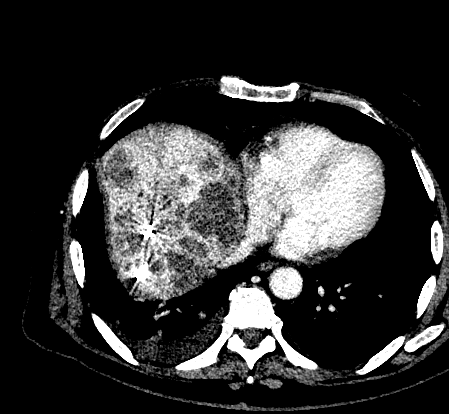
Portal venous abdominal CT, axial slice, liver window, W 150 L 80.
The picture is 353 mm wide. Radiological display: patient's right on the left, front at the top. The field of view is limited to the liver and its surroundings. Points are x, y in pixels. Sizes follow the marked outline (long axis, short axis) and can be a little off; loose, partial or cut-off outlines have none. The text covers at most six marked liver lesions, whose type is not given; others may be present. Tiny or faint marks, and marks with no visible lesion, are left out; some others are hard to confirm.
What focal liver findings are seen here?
One marked liver lesion appears as four separate parts on this slice. (1a) Large heterogeneous part in the liver, at (163, 239). (1b) 32 x 27 mm round hypoattenuating part in the right hepatic lobe, at (117, 170). (1c) 19 x 17 mm rounded hypoattenuating part in the left liver lobe, at (211, 164). (1d) Hypoattenuating part, 8 mm, in the liver, at (183, 181).
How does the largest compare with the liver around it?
Part 1a's attenuation is heterogeneous, from about 35 to 150 HU. It contains markedly hyperattenuating material (over 1000 HU).